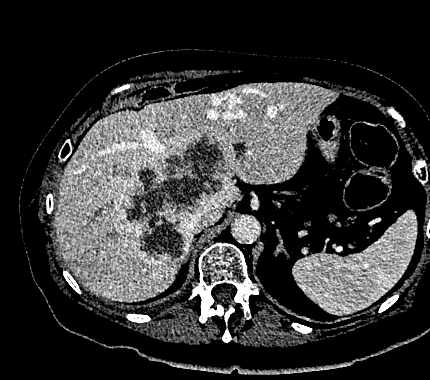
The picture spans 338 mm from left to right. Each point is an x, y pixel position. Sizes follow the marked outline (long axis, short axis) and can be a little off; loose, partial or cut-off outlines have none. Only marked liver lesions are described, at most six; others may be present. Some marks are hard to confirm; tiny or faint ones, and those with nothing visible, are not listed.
Portal venous CT of the liver, axial image, narrow liver window (level 90, width 180 HU).
Findings: There is a large hypoattenuating mass lesion in the liver. Its attenuation is about 60 HU; the adjacent liver is about 110 HU. It enhances only in part, measuring from about 15 to 130 HU. Position: (162, 195).
IMPRESSION: Large hypoattenuating mass lesion in the liver.